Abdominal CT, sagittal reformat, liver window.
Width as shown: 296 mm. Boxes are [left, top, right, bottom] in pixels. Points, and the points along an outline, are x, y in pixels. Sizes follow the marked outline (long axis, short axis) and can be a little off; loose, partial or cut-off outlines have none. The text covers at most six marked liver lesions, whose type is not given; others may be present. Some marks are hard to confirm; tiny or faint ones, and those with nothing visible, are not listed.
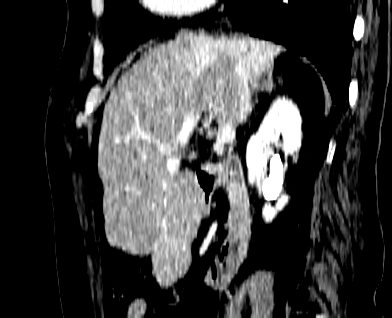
{"findings": "At least two marked liver lesions are seen on this plane. (1) Mildly hypoattenuating lesion, 4.9 x 4.0 cm, mostly in the right hepatic lobe, within [192, 52, 243, 114]. (2) Hypoattenuating lesion, in the liver, at (182, 43).", "appearance": "Lesion 1 measures about 75 HU against about 90 HU in the liver around it.", "impression": "Multiple liver lesions, up to 4.9 cm here."}